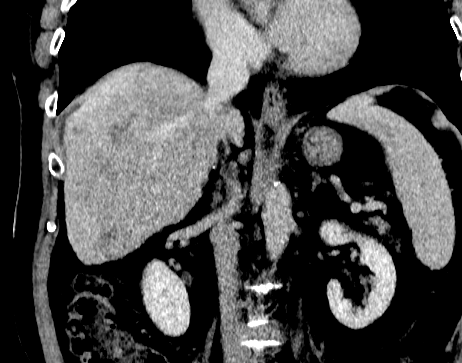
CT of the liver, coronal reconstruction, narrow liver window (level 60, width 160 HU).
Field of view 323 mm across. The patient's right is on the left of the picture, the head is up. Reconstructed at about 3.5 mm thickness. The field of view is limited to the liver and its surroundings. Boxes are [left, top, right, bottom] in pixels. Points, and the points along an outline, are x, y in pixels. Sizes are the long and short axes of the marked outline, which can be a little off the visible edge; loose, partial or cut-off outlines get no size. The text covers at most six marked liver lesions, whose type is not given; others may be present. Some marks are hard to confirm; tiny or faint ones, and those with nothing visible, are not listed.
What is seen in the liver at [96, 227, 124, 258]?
Rounded slightly hypoattenuating lesion in the right lobe, subcapsular, about 2.2 x 2.0 cm. It is hypoattenuating to the liver parenchyma by about 10 HU (70 versus 80 HU).
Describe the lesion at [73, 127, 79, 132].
Hypoattenuating lesion in the right hepatic lobe, about 0.5 cm. It is too small to characterize.
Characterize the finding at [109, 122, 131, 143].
Rounded hypoattenuating lesion in the right hepatic lobe, about 1.7 x 1.6 cm. It measures about 65 HU against about 85 HU in the liver around it.